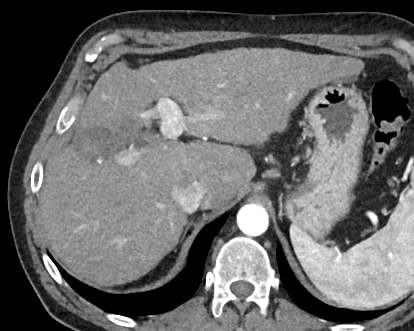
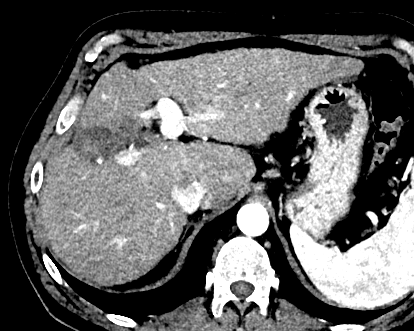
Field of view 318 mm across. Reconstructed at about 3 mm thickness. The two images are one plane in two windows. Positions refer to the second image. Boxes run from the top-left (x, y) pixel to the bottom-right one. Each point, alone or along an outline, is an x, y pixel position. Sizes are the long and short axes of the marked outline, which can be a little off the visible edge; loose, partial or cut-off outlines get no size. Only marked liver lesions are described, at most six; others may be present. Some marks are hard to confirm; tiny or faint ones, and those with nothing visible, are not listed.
CT abdomen, axial slice, shown in an abdominal window and a narrow liver window.
On this image: This slice shows a hypoattenuating lesion in the right hepatic lobe. Its attenuation is about 35 HU; the adjacent liver is about 60 HU. It lies at (95, 143).
Summary: Hypoattenuating lesion in the right hepatic lobe on this slice.